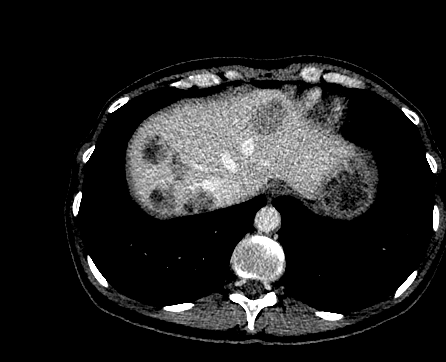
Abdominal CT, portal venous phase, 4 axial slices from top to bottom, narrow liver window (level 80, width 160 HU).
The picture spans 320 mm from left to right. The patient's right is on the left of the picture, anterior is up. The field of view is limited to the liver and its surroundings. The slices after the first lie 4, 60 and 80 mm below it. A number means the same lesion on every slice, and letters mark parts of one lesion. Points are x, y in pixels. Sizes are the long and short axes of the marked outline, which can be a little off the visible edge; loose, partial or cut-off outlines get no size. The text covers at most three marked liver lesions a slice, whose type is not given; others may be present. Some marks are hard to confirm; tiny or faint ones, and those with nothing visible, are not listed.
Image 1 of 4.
There are four marked areas on this slice; they are parts of three liver lesions. (1) Lobulated hypoattenuating mass lesion, 40 by 21 mm overall, in the liver, at (155, 150). (2) Hypoattenuating lesion, 29 by 23 mm, in the left liver lobe, at (268, 118). (3a) Hypoattenuating, poorly enhancing part, 21 by 20 mm, in the right liver lobe, at (165, 200). Lesion 1 measures about 65 HU against about 100 HU in the liver around it. It is partially enhancing, ranging from about 30 to 95 HU.
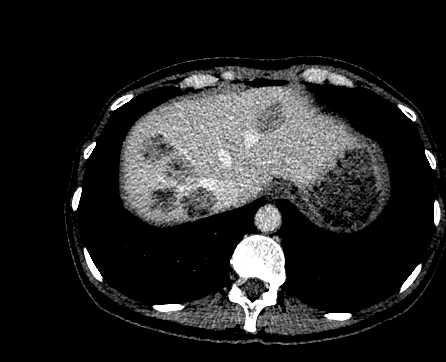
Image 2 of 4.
This slice shows three marked liver lesions. (3) Lobulated hypoattenuating, poorly enhancing lesion, 48 by 20 mm overall, mostly in the right hepatic lobe, at (198, 202). (1) Lobulated hypoattenuating mass lesion in the liver, 43 by 21 mm overall, at (156, 148). (2) 26 by 19 mm ovoid hypoattenuating lesion in the left liver lobe, at (271, 117). Lesion 3 is hypoattenuating to the liver parenchyma by about 45 HU (55 versus 100 HU). Its outline is notched, as when neighboring lesions touch.
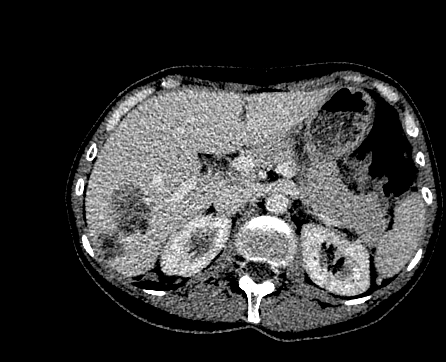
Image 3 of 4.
(4) There is a lobulated poorly enhancing, hypoattenuating mass lesion in the right liver lobe, measuring about 57 by 32 mm overall. It is hypoattenuating to the liver parenchyma by about 40 HU (60 versus 100 HU). It may consist of adjoining lesions.
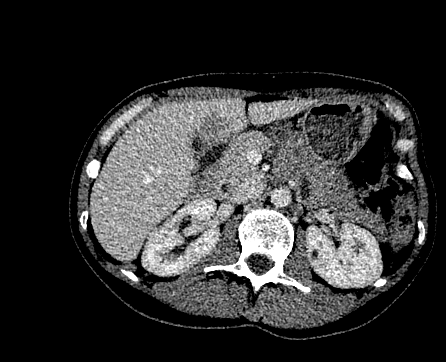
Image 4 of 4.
(5) Hypoattenuating focal lesion in the liver, about 26 by 20 mm. It is hypoattenuating to the liver parenchyma by about 20 HU (75 versus 95 HU).
Summary: Five marked liver lesions are seen on these slices in both lobes. The largest has a longest axial diameter of 57 mm over all slices, spans 42 mm from top to bottom and holds about 27 mL.